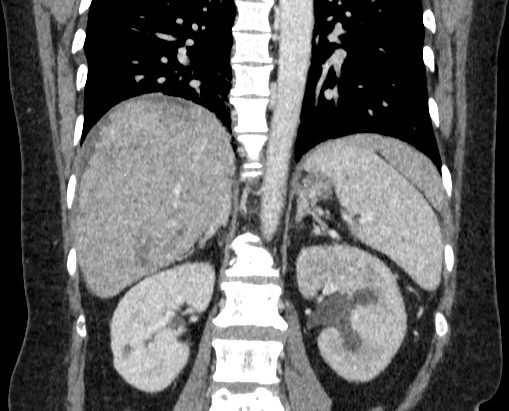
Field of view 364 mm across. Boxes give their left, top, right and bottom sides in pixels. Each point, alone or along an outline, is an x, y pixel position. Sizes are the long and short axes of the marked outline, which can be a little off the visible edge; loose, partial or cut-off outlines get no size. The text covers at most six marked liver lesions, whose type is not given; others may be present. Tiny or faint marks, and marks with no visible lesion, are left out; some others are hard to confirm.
CT abdomen, portal venous phase, coronal reformat, abdominal window (level 40, width 400 HU).
There is a hypoattenuating, poorly enhancing focal lesion in the right hepatic lobe. Its attenuation is about 55 HU; the adjacent liver is about 95 HU. Location on the image: (143, 244).